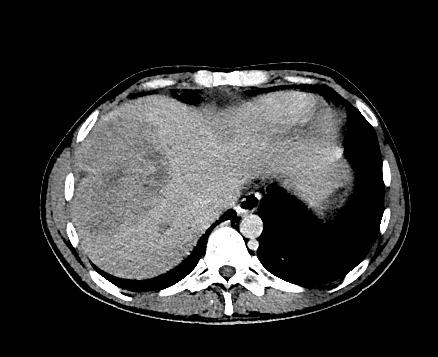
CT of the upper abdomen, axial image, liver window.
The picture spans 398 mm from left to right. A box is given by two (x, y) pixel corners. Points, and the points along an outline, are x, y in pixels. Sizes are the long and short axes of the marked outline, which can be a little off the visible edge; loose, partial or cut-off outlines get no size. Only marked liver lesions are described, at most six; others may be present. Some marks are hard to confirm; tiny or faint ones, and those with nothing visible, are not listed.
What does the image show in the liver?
This slice shows two marked liver lesions. (1) 114 by 83 mm ovoid faintly hypoattenuating lesion mainly in the right lobe, outline (116, 114) (127, 114) (133, 116) (137, 119) (149, 123) (153, 127) (153, 139) (167, 161) (169, 180) (162, 191) (162, 195) (156, 199) (150, 208) (134, 222) (125, 223) (111, 232) (93, 234) (82, 225) (82, 210) (77, 200) (78, 174) (81, 157) (90, 134) (105, 119). (2) Hypoattenuating focal lesion, in the right liver lobe, at (164, 227). This slice passes near its upper end.
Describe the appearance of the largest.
Lesion 1's attenuation is about 65 HU; the adjacent liver is about 75 HU.